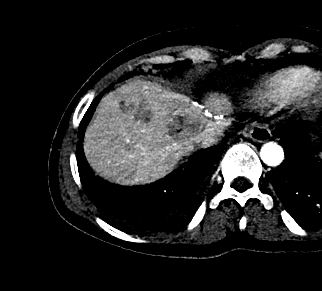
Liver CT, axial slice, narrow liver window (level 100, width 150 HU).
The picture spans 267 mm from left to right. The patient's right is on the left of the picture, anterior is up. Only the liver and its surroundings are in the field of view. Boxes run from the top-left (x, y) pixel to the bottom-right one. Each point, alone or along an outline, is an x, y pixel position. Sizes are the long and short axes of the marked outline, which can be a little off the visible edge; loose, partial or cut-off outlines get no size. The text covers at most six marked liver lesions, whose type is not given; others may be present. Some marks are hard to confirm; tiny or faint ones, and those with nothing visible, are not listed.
- Findings: Two marked liver lesions are seen on this slice. (1) Hypoattenuating mass lesion, 30 x 22 mm, mostly in the right hepatic lobe, within (167, 115) to (202, 141). (2) Lobulated hypoattenuating focal lesion, 29 x 12 mm overall, in the right hepatic lobe, toward the front, outline 121,102 130,103 135,107 141,105 145,107 151,112 150,120 147,122 142,121 135,116 132,110 128,111 122,110 120,106.
- Appearance: Lesion 1 is hypoattenuating to the liver parenchyma by about 30 HU (80 versus 110 HU).
- Impression: Multiple liver lesions in the right lobe, up to 3.0 cm here.